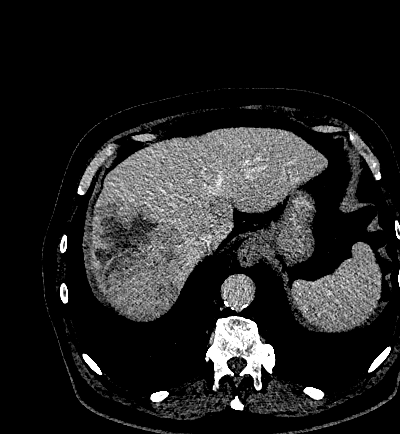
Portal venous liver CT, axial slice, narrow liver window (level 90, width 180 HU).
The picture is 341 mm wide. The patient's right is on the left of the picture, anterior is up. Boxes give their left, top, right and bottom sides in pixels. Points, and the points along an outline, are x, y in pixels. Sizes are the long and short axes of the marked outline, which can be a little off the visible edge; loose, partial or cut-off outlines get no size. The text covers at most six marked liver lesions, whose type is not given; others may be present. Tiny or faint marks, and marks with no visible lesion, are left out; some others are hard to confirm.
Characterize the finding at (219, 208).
Mildly hypoattenuating lesion in the left lobe, about 26 x 22 mm. It is hypoattenuating to the liver parenchyma by about 15 HU (85 versus 100 HU).
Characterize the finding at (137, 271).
Hypoattenuating mass lesion mainly in the right lobe, abutting the liver capsule, about 108 x 77 mm. It is hypoattenuating to the liver parenchyma by about 20 HU (75 versus 95 HU).